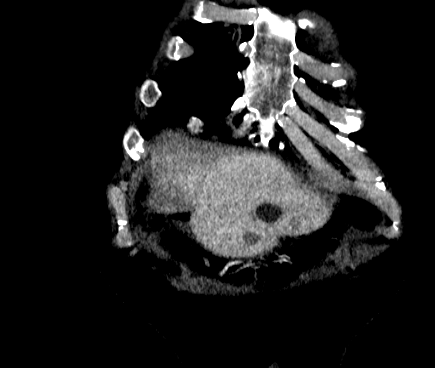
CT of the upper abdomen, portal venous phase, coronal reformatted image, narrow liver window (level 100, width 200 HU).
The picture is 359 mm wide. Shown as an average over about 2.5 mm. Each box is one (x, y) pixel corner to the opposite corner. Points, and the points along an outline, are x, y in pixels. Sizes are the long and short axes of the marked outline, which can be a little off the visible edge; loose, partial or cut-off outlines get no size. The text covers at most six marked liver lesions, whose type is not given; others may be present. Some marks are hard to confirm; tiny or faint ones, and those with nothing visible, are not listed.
FINDINGS: This plane shows at least two marked liver lesions. (1) 20 x 16 mm hypoattenuating lesion in the left lobe, within (256, 204) to (280, 223). (2) Hypoattenuating focal lesion, 14 x 11 mm, in the left lobe, within (243, 232) to (259, 245). Lesion 1 is hypoattenuating to the liver parenchyma by about 90 HU (25 versus 115 HU). Its margin is well defined.
Summary: Multiple liver lesions in the left lobe, up to 2.0 cm here.